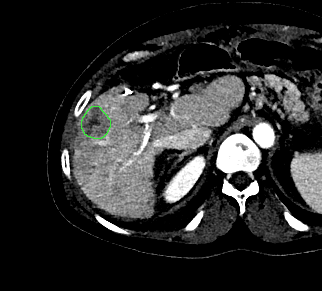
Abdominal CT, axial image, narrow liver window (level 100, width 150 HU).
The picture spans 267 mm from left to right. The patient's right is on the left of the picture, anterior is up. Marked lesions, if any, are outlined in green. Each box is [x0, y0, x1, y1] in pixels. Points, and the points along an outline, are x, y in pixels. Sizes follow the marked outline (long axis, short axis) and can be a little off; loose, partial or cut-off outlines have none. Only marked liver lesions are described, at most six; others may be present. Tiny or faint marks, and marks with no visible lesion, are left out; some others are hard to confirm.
There is a round hypoattenuating focal lesion in the right liver lobe, measuring about 26 x 24 mm. It is hypoattenuating to the liver parenchyma by about 25 HU (80 versus 105 HU).